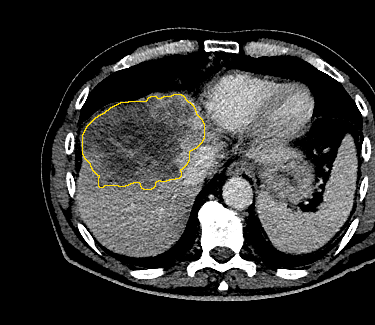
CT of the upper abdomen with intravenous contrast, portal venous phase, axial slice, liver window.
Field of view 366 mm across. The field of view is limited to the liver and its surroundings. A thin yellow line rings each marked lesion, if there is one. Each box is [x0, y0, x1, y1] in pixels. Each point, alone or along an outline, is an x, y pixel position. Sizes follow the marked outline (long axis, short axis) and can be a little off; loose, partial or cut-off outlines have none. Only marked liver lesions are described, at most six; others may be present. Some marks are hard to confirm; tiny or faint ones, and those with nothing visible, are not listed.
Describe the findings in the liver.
A poorly enhancing, hypoattenuating mass lesion is seen mainly in the right lobe; it measures about 121 x 87 mm on this slice.
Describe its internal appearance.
Its attenuation is about 45 HU; the adjacent liver is about 80 HU.